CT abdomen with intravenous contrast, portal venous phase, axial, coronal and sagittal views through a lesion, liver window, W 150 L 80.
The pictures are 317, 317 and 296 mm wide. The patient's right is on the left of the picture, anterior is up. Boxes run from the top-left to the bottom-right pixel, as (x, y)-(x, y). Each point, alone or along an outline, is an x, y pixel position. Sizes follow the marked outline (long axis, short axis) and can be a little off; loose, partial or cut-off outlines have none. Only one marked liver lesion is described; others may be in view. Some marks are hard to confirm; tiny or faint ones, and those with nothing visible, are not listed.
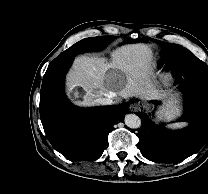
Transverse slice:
This slice shows a rounded hypoattenuating lesion mostly in the left hepatic lobe, about 3.9 x 3.8 cm. It is hypoattenuating to the liver parenchyma by about 30 HU (70 versus 100 HU). It lies within (103, 68)-(126, 91).
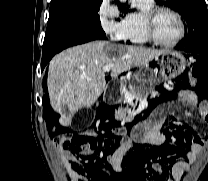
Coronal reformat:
3.7 x 2.8 cm. Its bounding box is (103, 41)-(126, 58).
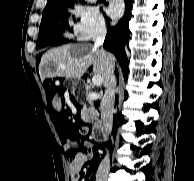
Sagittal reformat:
3.9 x 2.6 cm. Position: (68, 41)-(92, 58).
Impression: The lesion is 3.7 x 3.8 x 2.8 cm in extent (transverse x anteroposterior x craniocaudal), about 20 mL.